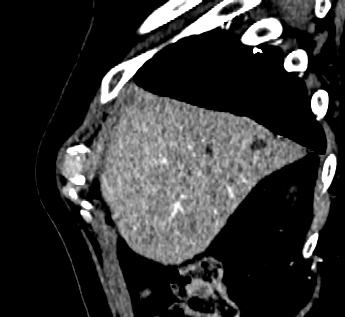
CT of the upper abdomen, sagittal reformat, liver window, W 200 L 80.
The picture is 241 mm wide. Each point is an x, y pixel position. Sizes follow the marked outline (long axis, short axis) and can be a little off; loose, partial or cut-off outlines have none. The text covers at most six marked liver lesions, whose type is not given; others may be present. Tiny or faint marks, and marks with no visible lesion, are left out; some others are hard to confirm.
FINDINGS: This plane shows two marked liver lesions. (1) 11 by 8 mm ovoid hypoattenuating lesion in the right liver lobe, posteriorly, at (258, 143). (2) 5 by 3 mm hypoattenuating lesion in the right hepatic lobe, at (209, 150). Lesion 2 is too small to characterize. Lesion 1 is hypoattenuating to the liver parenchyma by about 65 HU (20 versus 85 HU). Its margin is well defined.
Impression: Multiple liver lesions in the right lobe, up to 1.1 cm here.